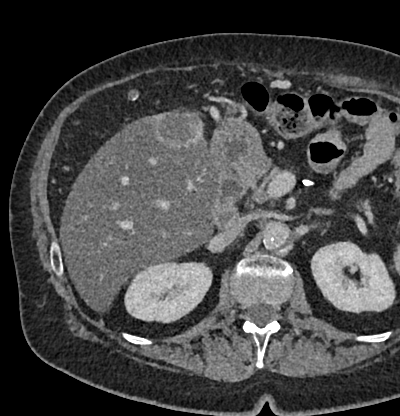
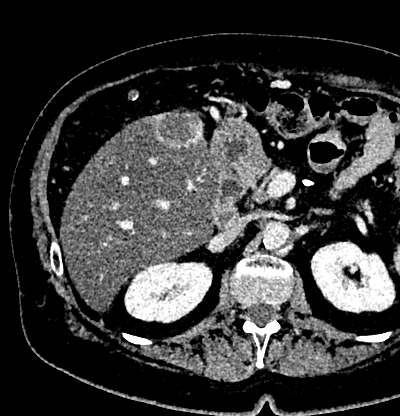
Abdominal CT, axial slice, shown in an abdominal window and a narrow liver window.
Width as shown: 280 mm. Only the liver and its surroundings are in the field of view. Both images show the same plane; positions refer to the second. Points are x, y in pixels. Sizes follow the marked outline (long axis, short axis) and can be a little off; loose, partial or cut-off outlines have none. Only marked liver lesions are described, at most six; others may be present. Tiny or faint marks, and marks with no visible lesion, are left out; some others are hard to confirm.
On this image: There is a nearly isoattenuating lesion in the liver, abutting the liver capsule, measuring about 3.0 x 2.3 cm. Its attenuation is about 30 HU; the adjacent liver is about 25 HU.
IMPRESSION: Nearly isoattenuating lesion in the liver, 3.0 cm on this slice.